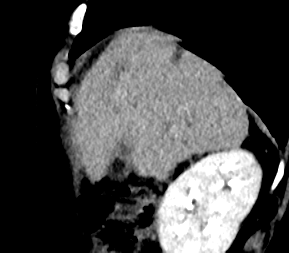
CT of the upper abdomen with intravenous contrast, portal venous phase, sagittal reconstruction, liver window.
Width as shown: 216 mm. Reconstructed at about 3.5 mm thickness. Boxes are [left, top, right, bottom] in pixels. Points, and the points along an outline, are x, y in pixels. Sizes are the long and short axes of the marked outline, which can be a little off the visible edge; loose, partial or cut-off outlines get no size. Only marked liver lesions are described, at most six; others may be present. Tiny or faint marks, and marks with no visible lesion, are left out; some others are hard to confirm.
There is an ovoid hypoattenuating, poorly enhancing focal lesion in the right liver lobe, measuring about 10 by 6 mm. It is hypoattenuating to the liver parenchyma by about 45 HU (50 versus 95 HU). Outline: 178,49 181,52 181,56 175,62 174,60 172,60 172,56 174,52.